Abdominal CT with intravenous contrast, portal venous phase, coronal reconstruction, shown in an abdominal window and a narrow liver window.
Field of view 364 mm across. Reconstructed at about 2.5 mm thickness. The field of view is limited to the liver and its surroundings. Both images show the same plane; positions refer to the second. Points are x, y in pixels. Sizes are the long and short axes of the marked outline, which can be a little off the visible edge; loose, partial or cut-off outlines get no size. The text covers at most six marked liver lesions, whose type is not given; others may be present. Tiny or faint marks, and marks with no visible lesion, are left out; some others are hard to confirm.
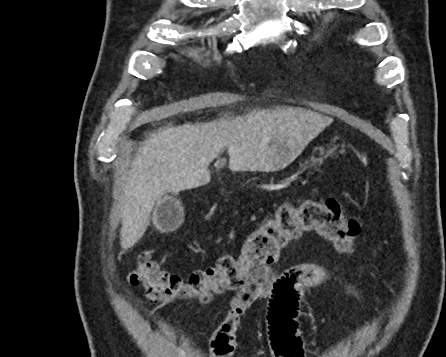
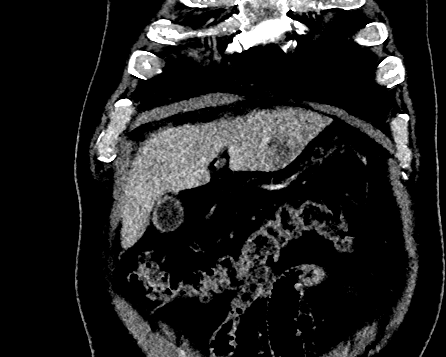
- Findings: A slightly hypoattenuating mass lesion is seen in the left hepatic lobe, subcapsular.
- Appearance: Its attenuation is about 60 HU; the adjacent liver is about 75 HU.
- Position: It lies at (284, 145).
- Impression: Slightly hypoattenuating mass lesion in the left hepatic lobe on this plane.